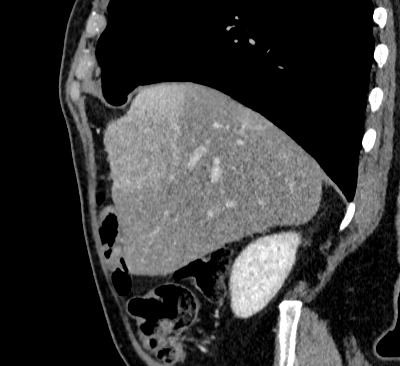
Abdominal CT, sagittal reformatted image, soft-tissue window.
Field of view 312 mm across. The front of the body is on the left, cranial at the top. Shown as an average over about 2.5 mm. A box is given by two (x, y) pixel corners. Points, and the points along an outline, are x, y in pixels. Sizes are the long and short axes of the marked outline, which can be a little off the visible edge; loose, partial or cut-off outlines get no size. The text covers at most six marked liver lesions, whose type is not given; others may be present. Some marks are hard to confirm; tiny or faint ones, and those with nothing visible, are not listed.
- Findings: At least two marked liver lesions are seen on this plane. (1) Lesion in the liver, at (144, 140). (2) Hyperattenuating lesion in the right liver lobe, toward the back, at (253, 121).
- Impression: Multiple liver lesions.